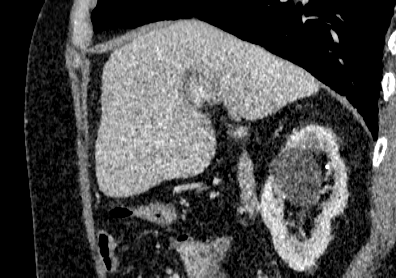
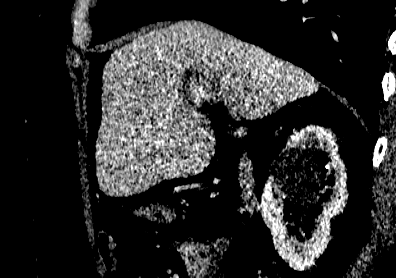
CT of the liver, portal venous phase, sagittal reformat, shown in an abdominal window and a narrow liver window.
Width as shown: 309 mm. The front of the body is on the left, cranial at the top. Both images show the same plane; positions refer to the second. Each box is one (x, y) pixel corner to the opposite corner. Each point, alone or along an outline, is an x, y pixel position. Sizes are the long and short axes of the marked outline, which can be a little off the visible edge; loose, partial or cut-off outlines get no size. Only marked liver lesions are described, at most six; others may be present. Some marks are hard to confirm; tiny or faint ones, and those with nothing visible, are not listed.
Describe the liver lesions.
Hypoattenuating focal lesion in the liver.
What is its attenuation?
It measures about 65 HU against about 105 HU in the liver around it. It enhances only in part, measuring from about 15 to 115 HU.
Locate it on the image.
Position: (192, 79).